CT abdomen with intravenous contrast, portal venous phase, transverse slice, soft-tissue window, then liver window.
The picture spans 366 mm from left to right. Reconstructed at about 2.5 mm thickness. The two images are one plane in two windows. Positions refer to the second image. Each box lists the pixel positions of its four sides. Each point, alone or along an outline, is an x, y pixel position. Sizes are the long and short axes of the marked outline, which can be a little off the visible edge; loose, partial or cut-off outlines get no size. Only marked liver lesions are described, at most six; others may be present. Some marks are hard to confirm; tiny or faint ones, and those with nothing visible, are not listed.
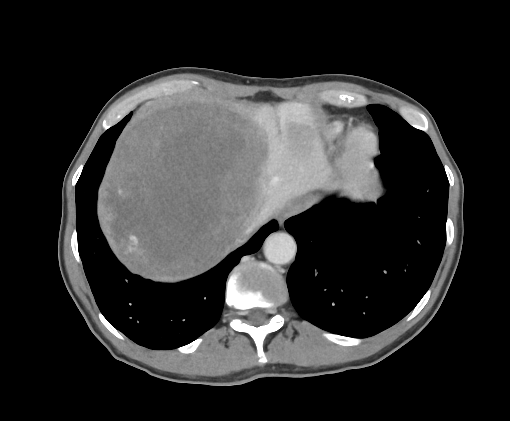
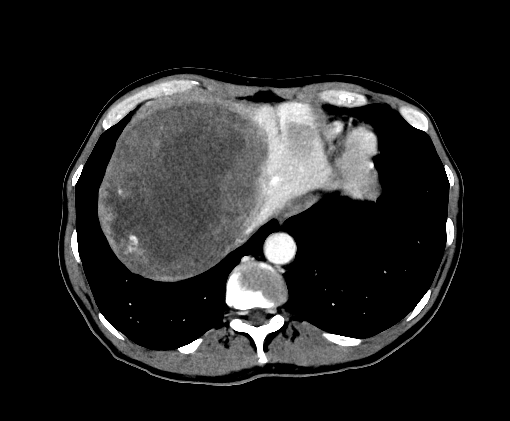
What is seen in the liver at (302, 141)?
Hypoattenuating lesion in the left lobe, about 2.9 x 2.3 cm. It measures about 95 HU against about 120 HU in the liver around it.
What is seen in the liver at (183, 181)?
Poorly enhancing, hypoattenuating mass lesion in the liver, subcapsular, about 14.1 x 11.1 cm. It measures about 45 HU against about 120 HU in the liver around it.